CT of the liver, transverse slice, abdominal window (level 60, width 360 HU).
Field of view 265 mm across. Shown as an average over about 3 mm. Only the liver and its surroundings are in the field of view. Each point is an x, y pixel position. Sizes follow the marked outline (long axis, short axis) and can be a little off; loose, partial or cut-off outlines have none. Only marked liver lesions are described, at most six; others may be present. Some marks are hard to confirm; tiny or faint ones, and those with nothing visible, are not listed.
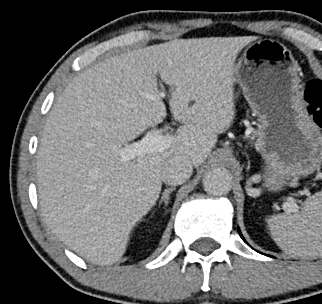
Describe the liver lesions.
Hypoattenuating lesion in the left liver lobe, about 7 x 5 mm. It is too small to characterize.
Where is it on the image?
Location on the image: (191, 102).